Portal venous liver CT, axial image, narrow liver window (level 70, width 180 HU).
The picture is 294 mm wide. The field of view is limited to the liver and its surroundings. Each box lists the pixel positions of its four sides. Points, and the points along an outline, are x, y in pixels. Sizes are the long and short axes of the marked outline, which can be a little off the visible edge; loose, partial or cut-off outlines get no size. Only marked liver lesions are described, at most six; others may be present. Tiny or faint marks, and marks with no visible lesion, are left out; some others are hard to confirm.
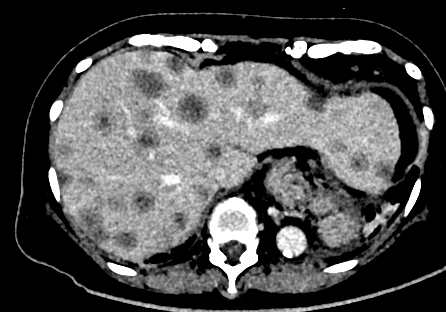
Description: This slice shows more than 12 marked liver lesions. (1a) Hypoattenuating, poorly enhancing part, in the right hepatic lobe, toward the back, at (90, 220). (2a) 26 by 18 mm ovoid hypoattenuating, poorly enhancing part in the liver, within left=131, top=68, right=166, bottom=98. (2b) 21 by 19 mm rounded poorly enhancing, hypoattenuating part in the liver, within left=177, top=94, right=207, bottom=122. (1b) Poorly enhancing, hypoattenuating part in the liver, at (179, 222). (3) Round hypoattenuating, poorly enhancing lesion, in the left liver lobe, at (226, 77). This slice passes near its upper end. (4) Poorly enhancing, hypoattenuating lesion, 14 by 13 mm, in the right hepatic lobe, within left=137, top=131, right=156, bottom=150. Part 1a's attenuation is about 60 HU; the adjacent liver is about 95 HU. It could be a cluster of lesions or two adjacent lesions that have merged.
Summary: Multiple liver lesions in both lobes. All are hypoattenuating to the liver.